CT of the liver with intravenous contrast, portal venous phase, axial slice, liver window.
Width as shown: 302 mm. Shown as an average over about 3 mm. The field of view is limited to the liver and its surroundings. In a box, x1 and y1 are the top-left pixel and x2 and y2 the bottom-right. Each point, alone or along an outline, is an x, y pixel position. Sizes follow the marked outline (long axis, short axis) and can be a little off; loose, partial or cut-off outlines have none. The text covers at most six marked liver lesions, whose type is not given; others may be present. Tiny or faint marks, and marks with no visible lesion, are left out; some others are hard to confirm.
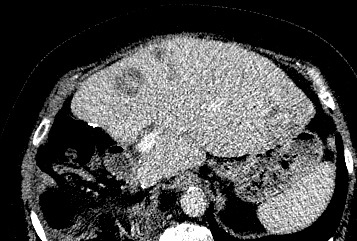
On this image: Three marked liver lesions are seen on this slice. (1) Slightly hypoattenuating mass lesion, in the liver, at (278, 128). (2) Round hypoattenuating lesion, 28 by 26 mm, in the liver, within x1=113 y1=67 x2=144 y2=96. (3) 14 by 12 mm round hypoattenuating, poorly enhancing focal lesion in the liver, within x1=151 y1=46 x2=166 y2=60. Lesion 1 is hypoattenuating to the liver parenchyma by about 15 HU (75 versus 90 HU).
Conclusion: Multiple liver lesions. All are hypoattenuating to the liver.